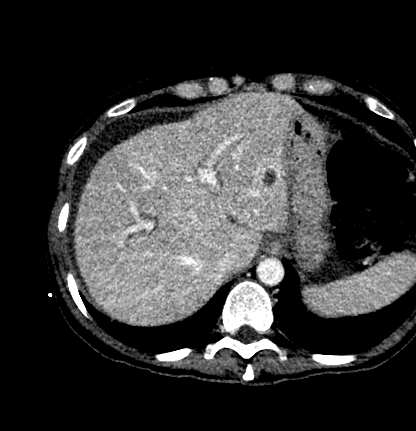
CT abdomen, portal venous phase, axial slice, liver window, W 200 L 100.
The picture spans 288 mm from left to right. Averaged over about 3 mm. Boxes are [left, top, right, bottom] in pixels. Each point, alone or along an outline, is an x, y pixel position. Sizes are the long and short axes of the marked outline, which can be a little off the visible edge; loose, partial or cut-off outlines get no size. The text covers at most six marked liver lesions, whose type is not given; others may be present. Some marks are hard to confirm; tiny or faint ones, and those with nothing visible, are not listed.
A hypoattenuating, poorly enhancing lesion is seen in the left lobe; it measures about 11 x 9 mm on this slice. Its attenuation is about 50 HU; the adjacent liver is about 130 HU. It is well circumscribed. Its bounding box is [263, 170, 275, 185].